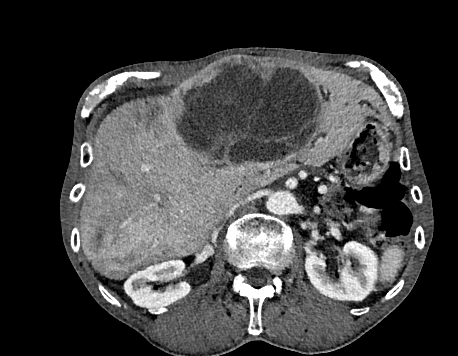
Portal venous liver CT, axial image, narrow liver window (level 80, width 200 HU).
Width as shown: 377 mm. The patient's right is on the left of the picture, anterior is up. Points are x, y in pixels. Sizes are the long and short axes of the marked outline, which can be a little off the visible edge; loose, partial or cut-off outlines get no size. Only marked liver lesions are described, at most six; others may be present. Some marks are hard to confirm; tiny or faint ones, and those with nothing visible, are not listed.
FINDINGS: There are three marked areas on this slice; they are parts of two liver lesions. (1a) Oval hypoattenuating part, 120 x 84 mm, mainly in the left lobe, at (248, 112). (1b) Hypoattenuating part in the liver, at (149, 117). (2) Hypoattenuating lesion in the right hepatic lobe, at (96, 242). Part 1a is hypoattenuating to the liver parenchyma by about 60 HU (30 versus 90 HU).
IMPRESSION: Multiple liver lesions in both lobes, up to 12.0 cm here. All are hypoattenuating to the liver.